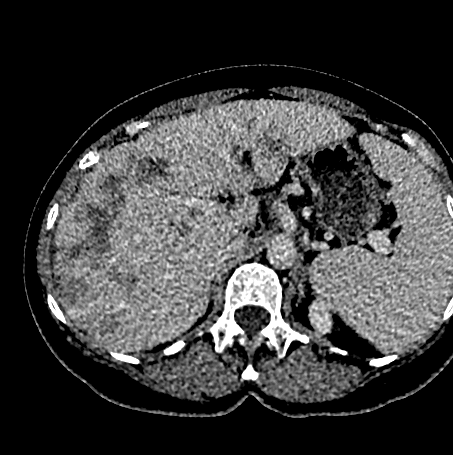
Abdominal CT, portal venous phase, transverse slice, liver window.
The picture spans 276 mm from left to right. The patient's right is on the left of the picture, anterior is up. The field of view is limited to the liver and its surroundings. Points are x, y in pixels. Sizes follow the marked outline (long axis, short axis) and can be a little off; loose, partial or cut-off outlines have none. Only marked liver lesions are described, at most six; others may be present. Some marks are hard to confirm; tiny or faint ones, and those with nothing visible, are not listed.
Description: This slice shows at least five marked areas, which belong to at least four liver lesions. (1a) Hypoattenuating part, 87 by 31 mm overall, mostly in the right hepatic lobe, at (99, 217). (1b) Round hypoattenuating part, 21 by 18 mm, in the right hepatic lobe, at (67, 288). (2) 20 by 14 mm oval hypoattenuating focal lesion in the left hepatic lobe, at (276, 146). (3) Hypoattenuating lesion, in the right liver lobe, at (108, 325). (4) Hypoattenuating lesion in the left lobe, at (250, 124). This slice passes near its lower end. Part 1a's attenuation is about 55 HU; the adjacent liver is about 90 HU. It is partially enhancing, ranging from about 30 to 90 HU. Its outline is notched, as when neighboring lesions touch.
IMPRESSION: Multiple liver lesions in both lobes, up to 8.7 cm here. All are hypoattenuating to the liver.